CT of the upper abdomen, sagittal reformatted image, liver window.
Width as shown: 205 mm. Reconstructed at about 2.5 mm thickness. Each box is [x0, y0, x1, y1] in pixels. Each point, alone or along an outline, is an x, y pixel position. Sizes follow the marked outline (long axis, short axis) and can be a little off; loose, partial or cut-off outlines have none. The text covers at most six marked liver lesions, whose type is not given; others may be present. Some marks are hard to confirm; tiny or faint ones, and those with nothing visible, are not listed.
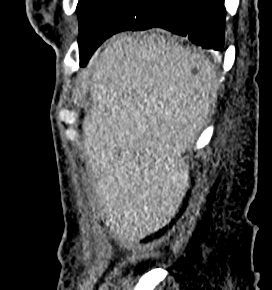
On this image: A hypoattenuating lesion is seen in the right liver lobe, toward the back; it measures about 0.7 cm on this plane. Its bounding box is [191, 66, 198, 75].
Conclusion: Hypoattenuating lesion, 7 mm, in the right liver lobe.